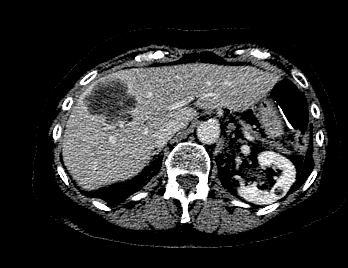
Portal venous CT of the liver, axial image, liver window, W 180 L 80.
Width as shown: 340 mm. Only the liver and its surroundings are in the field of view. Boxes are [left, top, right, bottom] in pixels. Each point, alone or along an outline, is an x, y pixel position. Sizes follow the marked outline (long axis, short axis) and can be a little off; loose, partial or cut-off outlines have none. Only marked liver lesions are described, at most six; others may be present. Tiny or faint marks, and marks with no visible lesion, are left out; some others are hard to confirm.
A poorly enhancing, hypoattenuating mass lesion is seen mainly in the right lobe; it measures about 52 by 42 mm on this slice. It is hypoattenuating to the liver parenchyma by about 55 HU (40 versus 95 HU). Position: [84, 79, 136, 123].